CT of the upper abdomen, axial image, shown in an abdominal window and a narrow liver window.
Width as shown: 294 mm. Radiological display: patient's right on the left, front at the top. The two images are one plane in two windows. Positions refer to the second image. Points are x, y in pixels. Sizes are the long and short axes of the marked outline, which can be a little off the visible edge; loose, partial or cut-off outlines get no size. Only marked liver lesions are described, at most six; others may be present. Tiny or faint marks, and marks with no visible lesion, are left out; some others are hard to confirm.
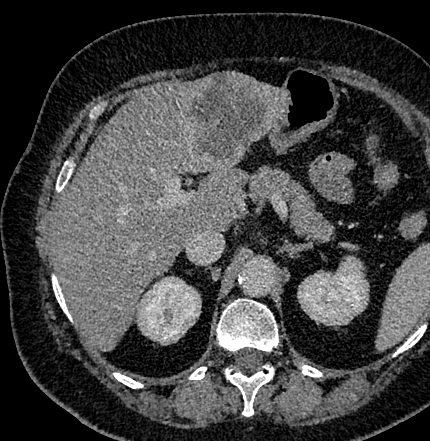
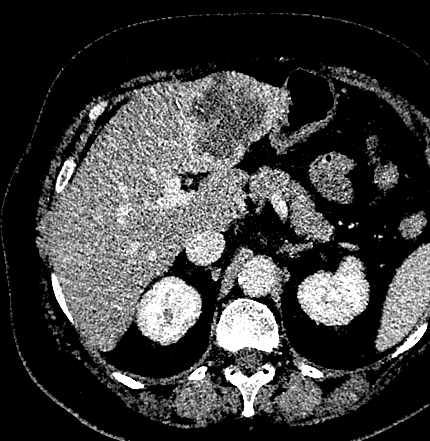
Findings: Hypoattenuating lesion in the left lobe, about 60 x 49 mm. It measures about 30 HU against about 70 HU in the liver around it.
Conclusion: Hypoattenuating lesion in the left lobe, up to 6.0 cm here.